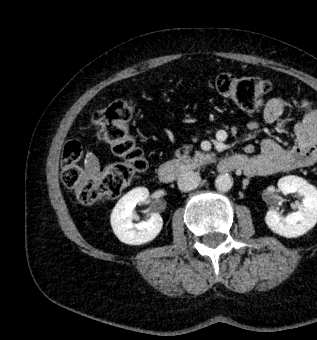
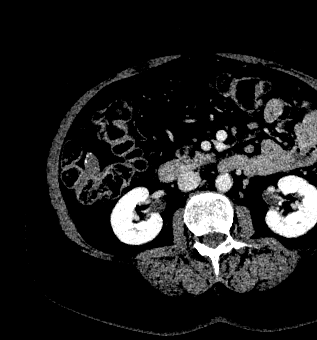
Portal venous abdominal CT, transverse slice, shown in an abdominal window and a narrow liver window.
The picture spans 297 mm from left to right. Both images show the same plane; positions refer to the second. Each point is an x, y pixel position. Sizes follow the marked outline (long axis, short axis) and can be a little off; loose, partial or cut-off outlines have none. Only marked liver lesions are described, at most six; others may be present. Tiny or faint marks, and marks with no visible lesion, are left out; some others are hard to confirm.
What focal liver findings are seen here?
There is an ovoid focal lesion in the right lobe, measuring about 2.0 x 1.4 cm.
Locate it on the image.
Location on the image: (91, 162).